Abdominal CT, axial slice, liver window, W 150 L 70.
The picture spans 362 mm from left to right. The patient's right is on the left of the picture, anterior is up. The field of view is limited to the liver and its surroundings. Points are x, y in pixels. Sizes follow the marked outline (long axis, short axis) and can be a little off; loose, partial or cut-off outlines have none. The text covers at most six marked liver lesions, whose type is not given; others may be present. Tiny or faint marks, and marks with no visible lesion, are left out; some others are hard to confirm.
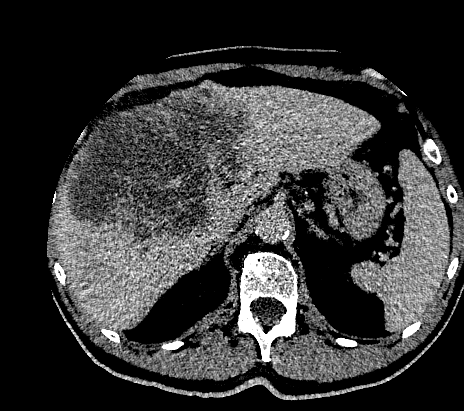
Description: There is a hypoattenuating lesion in the liver, measuring about 15.8 x 10.8 cm. It measures about 40 HU against about 75 HU in the liver around it.
IMPRESSION: Hypoattenuating lesion, 15.8 cm, in the liver.